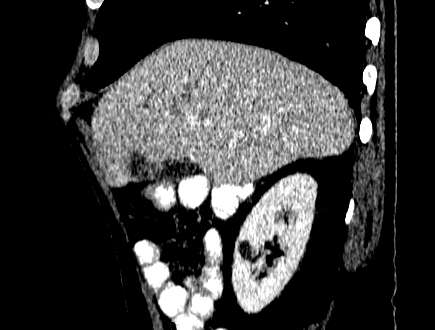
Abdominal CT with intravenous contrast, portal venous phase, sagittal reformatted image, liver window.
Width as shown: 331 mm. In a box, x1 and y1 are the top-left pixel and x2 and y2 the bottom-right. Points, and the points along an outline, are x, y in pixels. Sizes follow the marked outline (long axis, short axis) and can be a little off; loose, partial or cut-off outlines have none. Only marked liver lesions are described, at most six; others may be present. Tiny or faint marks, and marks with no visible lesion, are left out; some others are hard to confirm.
Round hypoattenuating focal lesion mostly in the right hepatic lobe, about 23 x 19 mm. It is hypoattenuating to the liver parenchyma by about 65 HU (35 versus 100 HU). It enhances only in part, measuring from about 5 to 70 HU. Position: x1=128 y1=152 x2=154 y2=177.